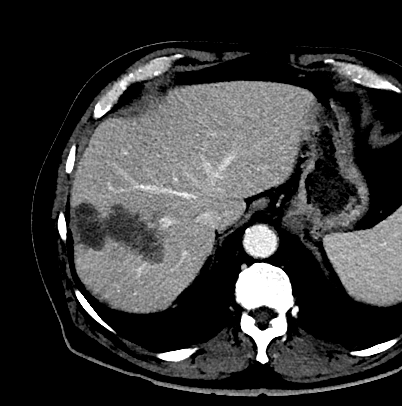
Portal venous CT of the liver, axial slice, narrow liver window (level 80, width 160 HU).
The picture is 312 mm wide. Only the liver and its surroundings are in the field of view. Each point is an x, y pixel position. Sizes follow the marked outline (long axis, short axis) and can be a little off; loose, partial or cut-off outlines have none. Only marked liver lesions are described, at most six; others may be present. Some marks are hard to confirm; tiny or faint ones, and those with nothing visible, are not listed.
Findings: A lobulated poorly enhancing, hypoattenuating mass is seen in the right lobe; it measures about 79 by 40 mm overall on this slice. It measures about 40 HU against about 90 HU in the liver around it. It may consist of adjoining lesions.
Summary: Lobulated poorly enhancing, hypoattenuating mass in the right lobe, up to 7.9 cm here.